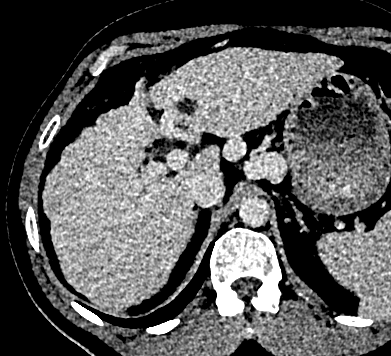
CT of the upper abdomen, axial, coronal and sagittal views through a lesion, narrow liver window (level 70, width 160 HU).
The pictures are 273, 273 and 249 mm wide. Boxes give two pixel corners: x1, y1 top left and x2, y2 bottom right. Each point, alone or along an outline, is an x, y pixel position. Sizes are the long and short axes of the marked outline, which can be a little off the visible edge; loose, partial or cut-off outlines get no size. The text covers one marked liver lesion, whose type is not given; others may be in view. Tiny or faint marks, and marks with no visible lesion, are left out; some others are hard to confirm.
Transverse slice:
This slice shows a hypoattenuating lesion in the liver, about 1.5 x 1.2 cm. Its attenuation is about 10 HU; the adjacent liver is about 100 HU. It is well defined. Its outline runs through 184,98 188,98 196,102 197,106 192,114 181,113 176,108 177,102.
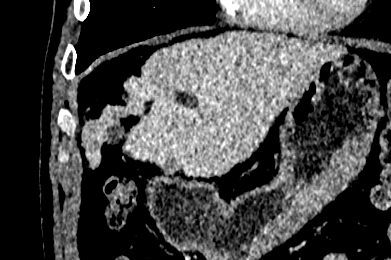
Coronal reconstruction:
1.7 x 1.2 cm. Outline: 179,92 192,93 197,100 197,105 194,108 185,108 184,106 180,105 175,99 176,94.
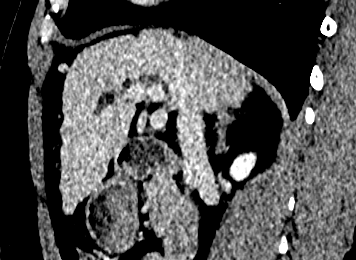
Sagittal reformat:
1.8 x 1.1 cm. Outline: 104,92 112,92 114,94 114,102 112,105 107,106 97,113 97,102 101,94.
IMPRESSION: Hypoattenuating lesion in the liver.